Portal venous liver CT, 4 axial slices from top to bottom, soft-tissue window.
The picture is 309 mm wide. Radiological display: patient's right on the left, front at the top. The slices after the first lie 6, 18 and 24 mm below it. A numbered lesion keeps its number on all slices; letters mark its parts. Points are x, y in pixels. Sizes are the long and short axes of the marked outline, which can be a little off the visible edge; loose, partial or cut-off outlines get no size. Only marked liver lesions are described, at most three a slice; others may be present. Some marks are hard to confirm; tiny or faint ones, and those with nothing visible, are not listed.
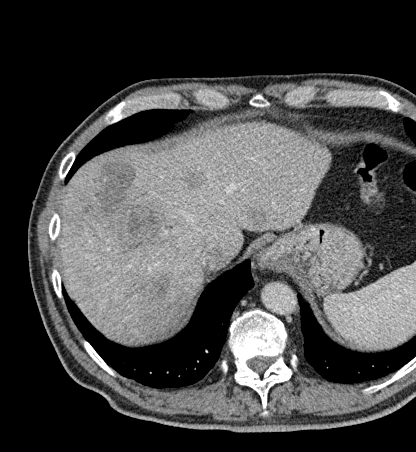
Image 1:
There are five marked areas on this slice; they are parts of four liver lesions. (1a) Large hypoattenuating, poorly enhancing part mainly in the right lobe, at (140, 225). (1b) Rounded hypoattenuating part, 23 x 19 mm, in the right hepatic lobe, at (156, 290). (2) Hypoattenuating focal lesion, 15 x 12 mm, in the left hepatic lobe, at (258, 218). Part 1a's attenuation is about 55 HU; the adjacent liver is about 90 HU. It could be a cluster of lesions or two adjacent lesions that have merged.
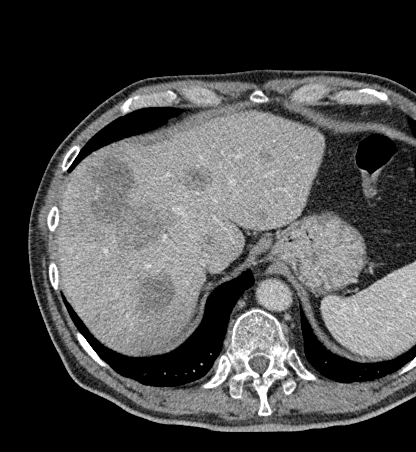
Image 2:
This slice shows at least six marked areas, which belong to at least five liver lesions. (1a) Lobulated hypoattenuating, poorly enhancing part mainly in the right lobe, 79 x 45 mm overall, at (111, 179). (1b) 34 x 28 mm hypoattenuating, poorly enhancing part in the right liver lobe, posteriorly, at (156, 293). (3) 22 x 18 mm hypoattenuating, poorly enhancing lesion in the liver, at (199, 179). Part 1a is hypoattenuating to the liver parenchyma by about 35 HU (55 versus 90 HU). It may consist of adjoining lesions.
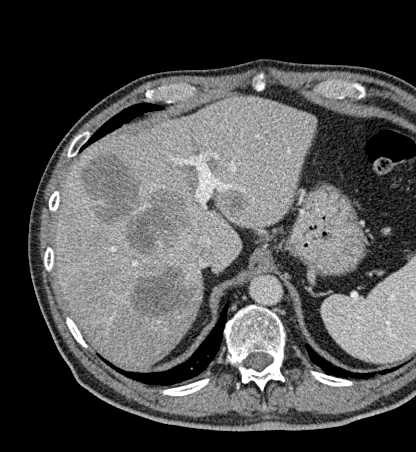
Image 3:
There are three marked areas on this slice; they are parts of two liver lesions. (1a) Lobulated poorly enhancing, hypoattenuating part mostly in the right hepatic lobe, 89 x 52 mm overall, at (110, 183). (1b) Oval poorly enhancing, hypoattenuating part, 48 x 33 mm, in the right liver lobe, posteriorly, at (163, 293). (4) 20 x 18 mm hypoattenuating, poorly enhancing lesion in the left hepatic lobe, at (234, 201). Part 1a's attenuation is about 50 HU; the adjacent liver is about 95 HU. It may consist of adjoining lesions.
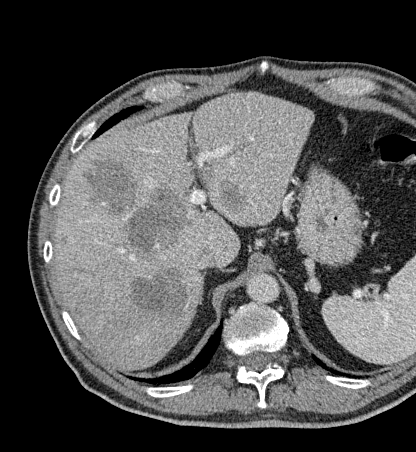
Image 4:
This slice shows four marked areas, which belong to three liver lesions. (1a) Lobulated hypoattenuating, poorly enhancing part, 85 x 52 mm overall, mainly in the right lobe, at (156, 225). (1b) 44 x 39 mm round poorly enhancing, hypoattenuating part in the right lobe, posteriorly, at (164, 294). (4) 25 x 19 mm hypoattenuating lesion in the left hepatic lobe, at (232, 198). Part 1a's attenuation is about 50 HU; the adjacent liver is about 100 HU. It may consist of adjoining lesions.
Conclusion: These slices show seven marked liver lesions in both lobes.